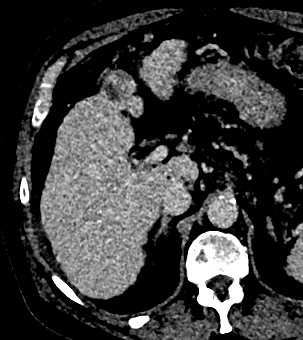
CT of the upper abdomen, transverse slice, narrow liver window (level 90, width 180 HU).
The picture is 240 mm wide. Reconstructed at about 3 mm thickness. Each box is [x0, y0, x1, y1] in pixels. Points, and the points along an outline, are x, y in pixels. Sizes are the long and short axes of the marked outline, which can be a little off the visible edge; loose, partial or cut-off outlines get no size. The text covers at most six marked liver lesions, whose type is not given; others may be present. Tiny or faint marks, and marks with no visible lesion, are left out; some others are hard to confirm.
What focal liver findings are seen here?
A hypoattenuating focal lesion is seen in the liver, subcapsular; it measures about 24 x 20 mm on this slice.
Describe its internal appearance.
It is hypoattenuating to the liver parenchyma by about 25 HU (75 versus 100 HU). It is heterogeneous, ranging from about 30 to 110 HU.
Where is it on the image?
It lies within [106, 70, 130, 98].